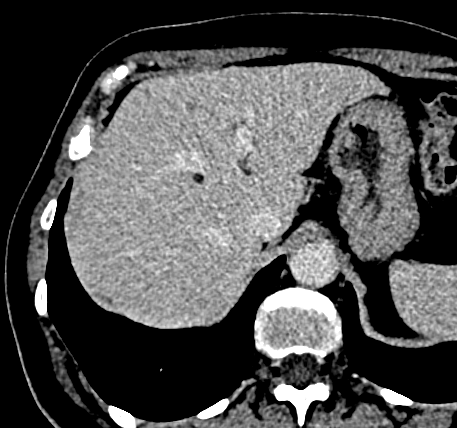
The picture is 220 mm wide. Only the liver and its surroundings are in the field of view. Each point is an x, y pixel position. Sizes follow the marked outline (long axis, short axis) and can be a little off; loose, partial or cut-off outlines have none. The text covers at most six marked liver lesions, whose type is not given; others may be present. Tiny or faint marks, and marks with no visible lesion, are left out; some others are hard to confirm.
Abdominal CT, axial image, narrow liver window (level 70, width 160 HU).
Hypoattenuating lesion in the liver, about 6 mm. It is too small to characterize. Position: (197, 178).